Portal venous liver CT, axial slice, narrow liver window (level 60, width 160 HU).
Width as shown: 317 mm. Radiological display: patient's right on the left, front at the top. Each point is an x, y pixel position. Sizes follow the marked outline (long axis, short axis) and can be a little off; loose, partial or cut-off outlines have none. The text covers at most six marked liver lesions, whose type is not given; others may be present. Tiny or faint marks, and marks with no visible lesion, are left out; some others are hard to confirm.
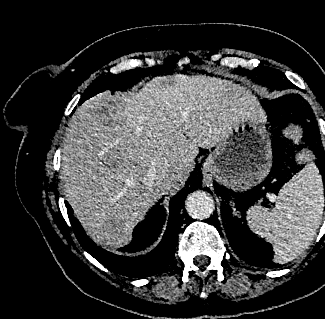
Description: Three marked liver lesions are seen on this slice. (1) Faintly hypoattenuating lesion mostly in the right hepatic lobe, at (114, 159). (2) Round faintly hypoattenuating lesion, 30 x 26 mm, mostly in the right hepatic lobe, at (106, 112). (3) 12 x 8 mm ovoid hypoattenuating lesion in the left lobe, at (166, 81). Lesion 1's attenuation is about 60 HU; the adjacent liver is about 75 HU. It could be a cluster of lesions or two adjacent lesions that have merged.
Conclusion: Three liver lesions in both lobes on this slice. All are hypoattenuating to the liver.